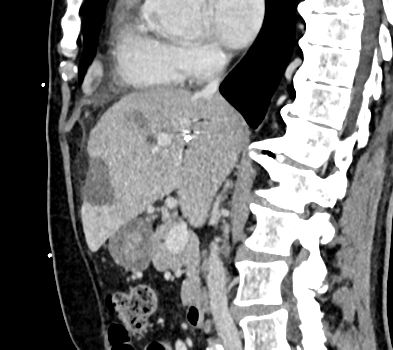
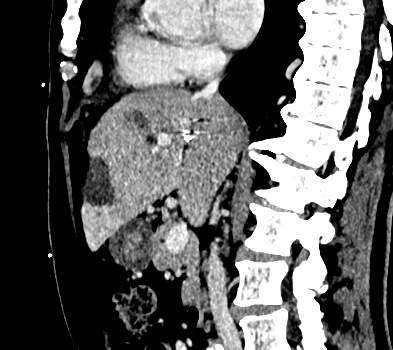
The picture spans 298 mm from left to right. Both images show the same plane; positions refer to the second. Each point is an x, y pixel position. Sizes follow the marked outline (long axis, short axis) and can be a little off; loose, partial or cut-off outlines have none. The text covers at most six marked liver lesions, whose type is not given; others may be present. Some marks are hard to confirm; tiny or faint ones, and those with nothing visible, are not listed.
Abdominal CT with intravenous contrast, portal venous phase, sagittal reformat, shown in an abdominal window and a narrow liver window.
FINDINGS: Two marked liver lesions are seen on this plane. (1) Oval hypoattenuating lesion in the left hepatic lobe, subcapsular, at (98, 190). Only its margin lies in this plane. (2) 1.8 x 1.6 cm hypoattenuating lesion in the left lobe, at (135, 120). Lesion 1 is hypoattenuating to the liver parenchyma by about 70 HU (40 versus 110 HU). It is well circumscribed.
Conclusion: Two liver lesions in the left lobe on this plane.